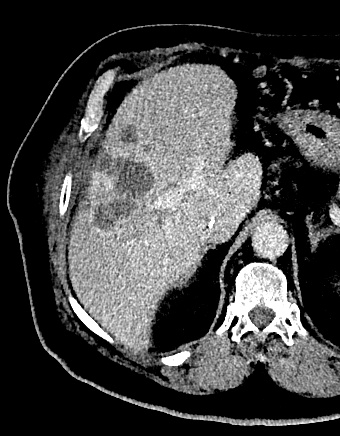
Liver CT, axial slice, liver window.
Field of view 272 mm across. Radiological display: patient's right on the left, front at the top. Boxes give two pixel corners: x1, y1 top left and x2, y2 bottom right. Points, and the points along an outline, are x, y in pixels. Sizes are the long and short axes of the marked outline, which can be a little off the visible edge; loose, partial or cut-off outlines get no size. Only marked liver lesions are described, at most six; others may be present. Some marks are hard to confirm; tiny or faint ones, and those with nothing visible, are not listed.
This slice shows three marked areas that join into one lesion outside it. (1a) Hypoattenuating part, 64 by 47 mm overall, in the right lobe, outline 102,155 128,158 135,162 143,163 148,167 153,178 150,189 142,196 133,200 133,208 129,214 119,219 115,225 109,229 102,229 93,223 93,208 100,203 109,201 114,196 112,179 106,174 92,169 94,162. (1b) 16 by 15 mm hypoattenuating part in the right liver lobe, outline 129,125 133,126 136,129 137,140 135,142 124,142 120,138 121,129. (1c) Hypoattenuating part, in the right liver lobe, at (86, 206). Part 1a is hypoattenuating to the liver parenchyma by about 40 HU (25 versus 65 HU). Its outline is notched, as when neighboring lesions touch.